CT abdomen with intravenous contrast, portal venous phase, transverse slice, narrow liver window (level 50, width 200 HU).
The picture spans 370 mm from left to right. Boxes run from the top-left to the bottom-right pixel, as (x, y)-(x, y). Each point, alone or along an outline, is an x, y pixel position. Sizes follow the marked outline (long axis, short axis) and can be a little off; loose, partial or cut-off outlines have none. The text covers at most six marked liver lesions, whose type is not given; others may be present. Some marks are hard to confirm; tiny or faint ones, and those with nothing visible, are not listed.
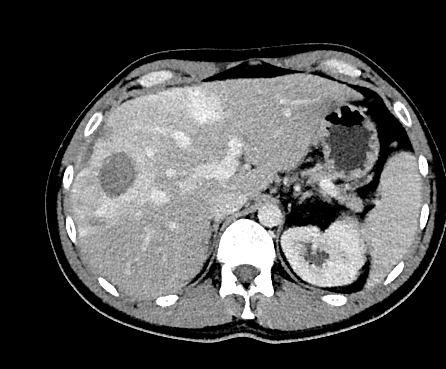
Description: There are three marked areas on this slice; they are parts of two liver lesions. (1) Large mass with heterogeneous contrast enhancement, in the right liver lobe, at (112, 174). This slice passes near its lower end. (2a) Mildly hypoattenuating part in the liver, at (214, 142). (2b) Faintly hyperattenuating part mostly in the left hepatic lobe, at (208, 100). Lesion 1 ranges from about 45 to 110 HU.
Impression: Multiple liver lesions in both lobes.